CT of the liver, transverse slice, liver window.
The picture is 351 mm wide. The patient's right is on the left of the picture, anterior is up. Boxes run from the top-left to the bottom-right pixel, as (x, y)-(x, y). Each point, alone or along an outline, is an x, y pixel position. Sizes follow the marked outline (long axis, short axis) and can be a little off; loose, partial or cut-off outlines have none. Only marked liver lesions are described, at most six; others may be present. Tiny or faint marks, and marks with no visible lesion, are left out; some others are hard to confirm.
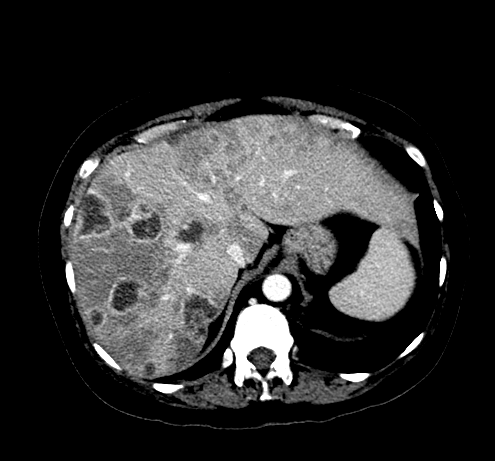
This slice shows eight marked areas, which belong to four liver lesions. (1a) Large hypoattenuating part, in the right hepatic lobe, at (147, 264). (1b) Hypoattenuating part in the right liver lobe, 63 by 30 mm overall, within (77, 195)-(164, 240). (2) Hypoattenuating lesion, 41 by 26 mm overall, mostly in the right hepatic lobe, abutting the liver capsule, within (175, 295)-(217, 350). (1c) Hypoattenuating part, in the right liver lobe, at (194, 232). (3a) Mildly hypoattenuating part, in the liver, at (188, 161). This slice passes near its upper end. (3b) Hypoattenuating part in the liver, at (174, 138). This slice passes near its upper end.